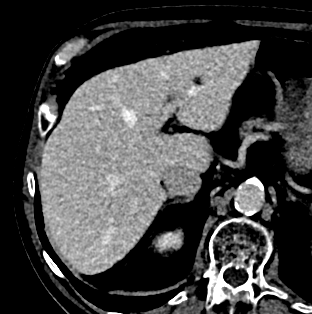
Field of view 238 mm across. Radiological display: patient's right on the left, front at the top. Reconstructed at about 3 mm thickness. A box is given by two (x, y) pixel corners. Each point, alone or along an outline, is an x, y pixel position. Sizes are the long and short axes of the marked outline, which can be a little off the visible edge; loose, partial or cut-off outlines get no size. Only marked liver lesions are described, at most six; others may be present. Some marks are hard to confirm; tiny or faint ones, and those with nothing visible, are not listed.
Liver CT, portal venous phase, transverse slice, liver window.
Findings: A hypoattenuating focal lesion is seen in the left liver lobe; it measures about 8 mm on this slice. At this size it is too small to characterize. Its outline runs through (196, 76) (201, 78) (202, 83) (199, 85) (194, 83) (193, 81) (194, 77).
Summary: Hypoattenuating focal lesion, 8 mm, in the left liver lobe.